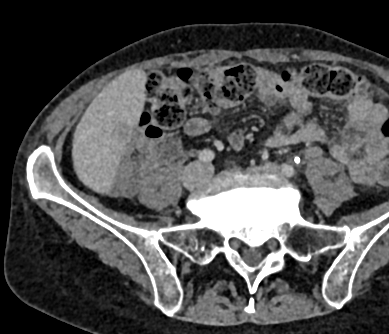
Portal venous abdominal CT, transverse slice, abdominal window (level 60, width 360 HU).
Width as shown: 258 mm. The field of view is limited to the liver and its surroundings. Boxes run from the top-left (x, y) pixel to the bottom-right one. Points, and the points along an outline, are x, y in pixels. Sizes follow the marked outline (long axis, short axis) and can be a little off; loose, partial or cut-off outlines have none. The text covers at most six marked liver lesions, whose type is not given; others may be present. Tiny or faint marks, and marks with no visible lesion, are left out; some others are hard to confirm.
{"findings": "This slice shows a hypoattenuating lesion in the right hepatic lobe, about 13 by 12 mm.", "appearance": "It measures about 70 HU against about 95 HU in the liver around it.", "position": "Its bounding box is (112, 122) to (130, 139).", "impression": "Hypoattenuating lesion in the right hepatic lobe, 1.3 cm on this slice."}